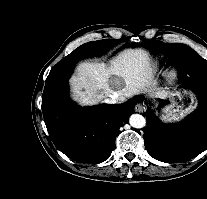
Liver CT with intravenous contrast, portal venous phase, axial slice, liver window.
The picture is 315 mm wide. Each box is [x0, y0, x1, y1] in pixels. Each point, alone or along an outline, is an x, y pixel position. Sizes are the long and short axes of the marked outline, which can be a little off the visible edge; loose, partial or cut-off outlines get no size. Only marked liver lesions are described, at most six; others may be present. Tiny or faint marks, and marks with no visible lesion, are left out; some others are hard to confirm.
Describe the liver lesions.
There is a rounded hypoattenuating lesion mostly in the left hepatic lobe, measuring about 29 by 25 mm.
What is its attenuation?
Its attenuation is about 85 HU; the adjacent liver is about 120 HU.
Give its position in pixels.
Position: [107, 75, 125, 90].